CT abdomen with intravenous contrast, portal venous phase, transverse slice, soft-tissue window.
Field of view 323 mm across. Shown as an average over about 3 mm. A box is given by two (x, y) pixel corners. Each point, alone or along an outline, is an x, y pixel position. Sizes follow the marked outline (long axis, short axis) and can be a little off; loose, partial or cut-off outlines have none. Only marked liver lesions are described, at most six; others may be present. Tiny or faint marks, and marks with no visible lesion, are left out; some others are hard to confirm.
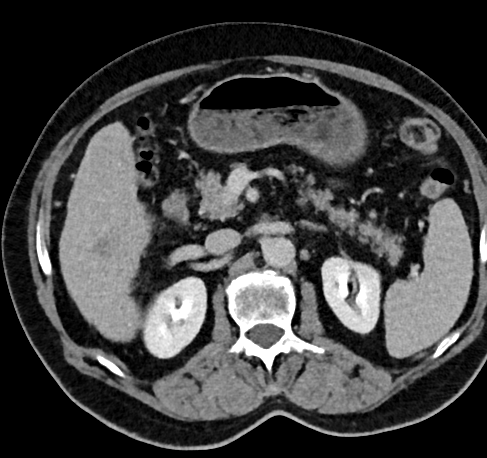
Description: A hypoattenuating focal lesion is seen in the right liver lobe; it measures about 17 x 14 mm on this slice. Its attenuation is about 65 HU; the adjacent liver is about 90 HU. Its edge follows (101, 237) (111, 238) (116, 243) (116, 248) (109, 257) (100, 257) (92, 251) (94, 243).
IMPRESSION: Hypoattenuating focal lesion in the right liver lobe, 1.7 cm on this slice.